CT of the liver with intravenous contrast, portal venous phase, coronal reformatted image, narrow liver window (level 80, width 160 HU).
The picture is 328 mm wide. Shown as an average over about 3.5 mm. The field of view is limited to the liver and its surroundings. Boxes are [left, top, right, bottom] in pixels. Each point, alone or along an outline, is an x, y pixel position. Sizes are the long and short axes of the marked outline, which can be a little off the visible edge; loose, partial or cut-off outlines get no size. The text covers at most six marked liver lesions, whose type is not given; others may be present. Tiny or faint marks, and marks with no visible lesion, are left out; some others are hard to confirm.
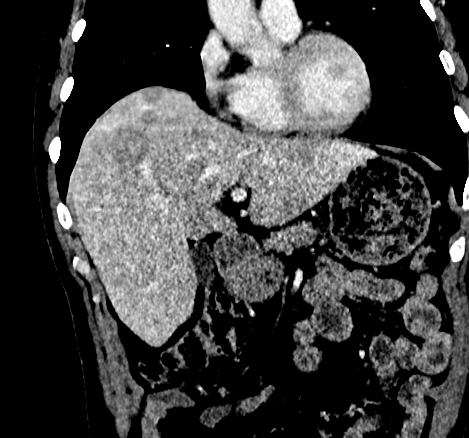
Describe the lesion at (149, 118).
Round hypoattenuating lesion in the liver, about 1.0 x 0.8 cm. It is hypoattenuating to the liver parenchyma by about 25 HU (85 versus 110 HU).
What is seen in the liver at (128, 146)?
Hypoattenuating lesion mostly in the right hepatic lobe, about 3.1 x 2.8 cm. Its attenuation is about 85 HU; the adjacent liver is about 105 HU.
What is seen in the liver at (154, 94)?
Round hypoattenuating lesion in the liver, subcapsular, about 1.3 x 1.1 cm. It is hypoattenuating to the liver parenchyma by about 20 HU (90 versus 110 HU).